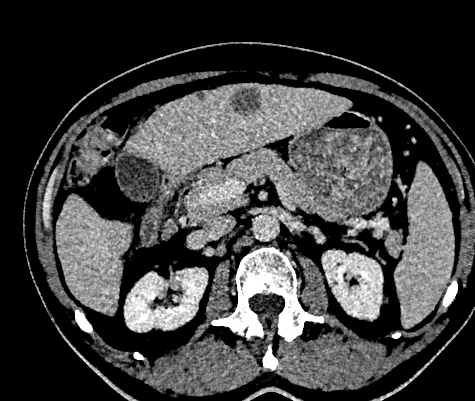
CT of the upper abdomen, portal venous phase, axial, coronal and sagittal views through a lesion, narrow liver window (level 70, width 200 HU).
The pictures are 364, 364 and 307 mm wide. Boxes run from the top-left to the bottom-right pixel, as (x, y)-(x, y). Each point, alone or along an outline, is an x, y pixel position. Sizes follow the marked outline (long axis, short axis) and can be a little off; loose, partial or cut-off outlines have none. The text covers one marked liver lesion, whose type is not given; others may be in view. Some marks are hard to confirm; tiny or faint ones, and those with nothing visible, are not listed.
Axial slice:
This slice shows a poorly enhancing, hypoattenuating lesion in the left lobe, about 24 x 22 mm. It measures about 40 HU against about 90 HU in the liver around it. Position: (231, 87)-(260, 115).
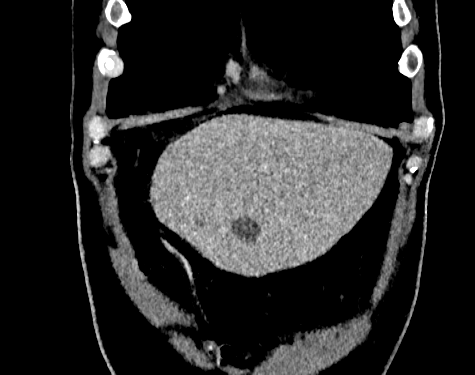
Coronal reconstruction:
23 x 21 mm. It lies within (231, 216)-(260, 243).
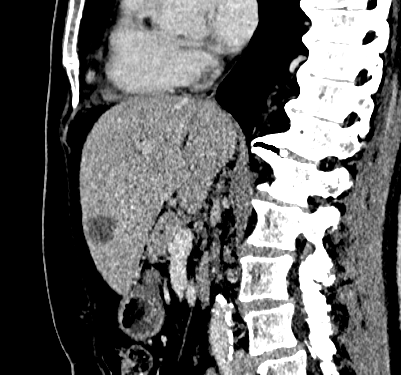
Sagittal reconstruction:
24 x 24 mm. Its bounding box is (87, 216)-(115, 243).
IMPRESSION: The lesion is 2.3 x 2.2 x 2.2 cm in extent (transverse x anteroposterior x craniocaudal), about 5.9 mL.